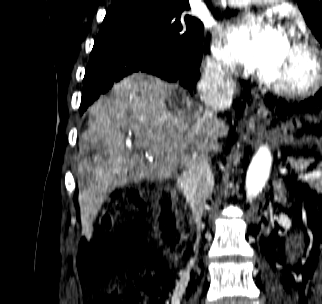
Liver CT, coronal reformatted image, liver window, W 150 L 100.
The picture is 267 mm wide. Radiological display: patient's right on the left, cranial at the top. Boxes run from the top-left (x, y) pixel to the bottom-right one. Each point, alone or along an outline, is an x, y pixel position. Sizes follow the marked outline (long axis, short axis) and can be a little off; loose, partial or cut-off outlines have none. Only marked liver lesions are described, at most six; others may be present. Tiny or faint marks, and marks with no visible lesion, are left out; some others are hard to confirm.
Description: This plane shows three marked liver lesions. (1) Lobulated hypoattenuating lesion in the right hepatic lobe, at (95, 154). (2) 32 x 22 mm ovoid hypoattenuating lesion mainly in the right lobe, within (166, 87) to (201, 119). (3) Hypoattenuating focal lesion in the right liver lobe, at (84, 123). Lesion 1 measures about 85 HU against about 105 HU in the liver around it. Its outline is notched, as when neighboring lesions touch.
Impression: Three liver lesions in the right lobe on this plane. All are hypoattenuating to the liver.